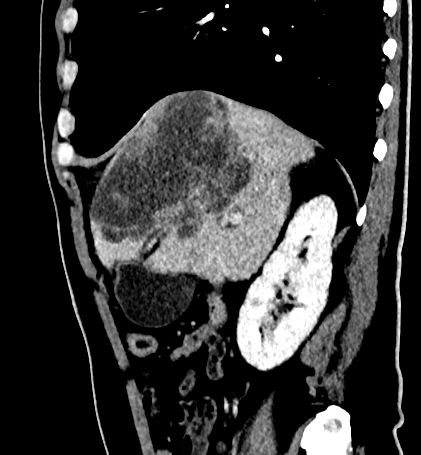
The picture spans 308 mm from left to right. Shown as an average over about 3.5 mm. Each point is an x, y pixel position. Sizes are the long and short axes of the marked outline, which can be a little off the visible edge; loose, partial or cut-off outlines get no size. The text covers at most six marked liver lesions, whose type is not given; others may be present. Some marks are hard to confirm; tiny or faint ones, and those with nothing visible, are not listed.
Liver CT with intravenous contrast, portal venous phase, sagittal reformatted image, liver window.
- Findings: This plane shows a hypoattenuating, poorly enhancing lesion mainly in the right lobe, subcapsular, about 13.3 x 8.8 cm.
- Appearance: It measures about 40 HU against about 90 HU in the liver around it.
- Impression: Hypoattenuating, poorly enhancing lesion mainly in the right lobe, up to 13.3 cm here.